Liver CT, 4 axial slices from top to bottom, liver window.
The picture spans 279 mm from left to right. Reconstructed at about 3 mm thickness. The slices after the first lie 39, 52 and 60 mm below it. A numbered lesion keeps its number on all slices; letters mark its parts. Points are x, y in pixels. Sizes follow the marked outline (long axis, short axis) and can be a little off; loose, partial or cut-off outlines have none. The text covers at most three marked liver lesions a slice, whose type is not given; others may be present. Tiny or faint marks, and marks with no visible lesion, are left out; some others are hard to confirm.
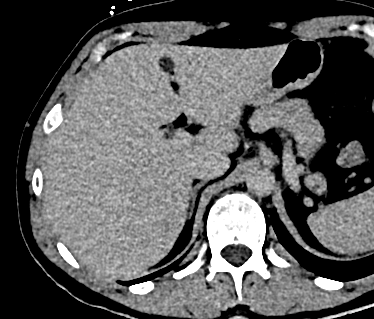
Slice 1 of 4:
(1) There is a rounded hypoattenuating lesion in the liver, measuring about 12 x 10 mm. It measures about 10 HU against about 75 HU in the liver around it. Its margin is well defined. Location on the image: (166, 63).
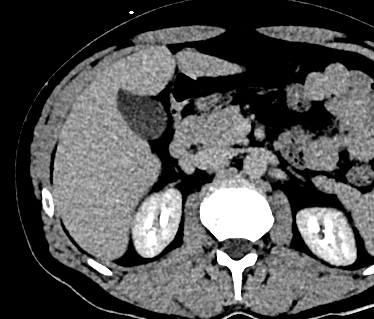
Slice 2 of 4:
No marked lesion here.
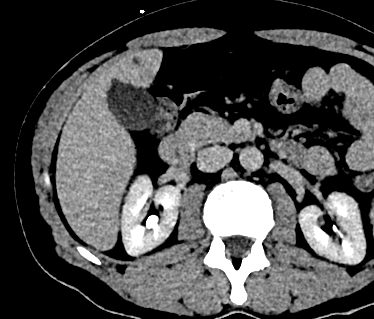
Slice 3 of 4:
(2) A hypoattenuating lesion is seen in the liver. It is larger on the slices below. Position: (136, 61).
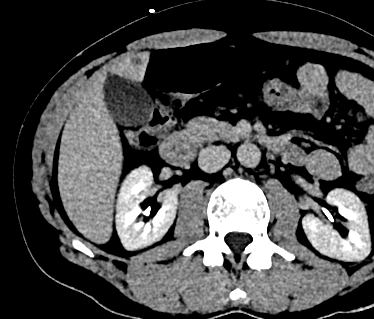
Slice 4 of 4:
(2) Hypoattenuating lesion in the liver, about 7 mm. Position: (136, 60).
Summary: These slices show two marked liver lesions. The largest spans 11 mm transverse, 11 mm anteroposterior and 12 mm craniocaudal, volume about 0.81 mL.